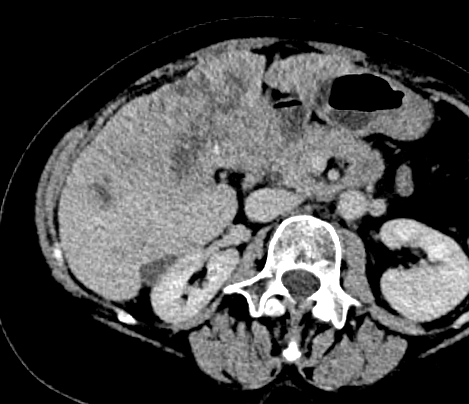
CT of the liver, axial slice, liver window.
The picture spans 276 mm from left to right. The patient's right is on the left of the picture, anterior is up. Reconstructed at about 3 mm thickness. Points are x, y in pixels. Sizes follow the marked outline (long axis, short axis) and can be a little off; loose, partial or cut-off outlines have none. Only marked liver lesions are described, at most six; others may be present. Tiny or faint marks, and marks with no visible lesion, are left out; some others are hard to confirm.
- Findings: One marked liver lesion appears as at least two separate parts on this slice. (1a) Large mildly hypoattenuating part in the liver, at (180, 126). (1b) 21 by 17 mm hypoattenuating part in the right hepatic lobe, at (103, 190).
- Appearance: Part 1a's attenuation is about 55 HU; the adjacent liver is about 70 HU. It could be a cluster of lesions or two adjacent lesions that have merged.